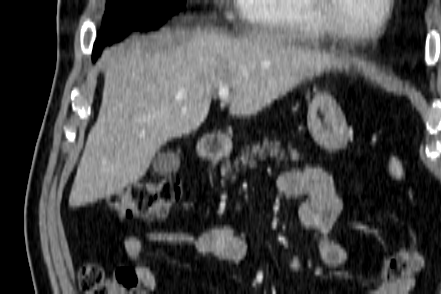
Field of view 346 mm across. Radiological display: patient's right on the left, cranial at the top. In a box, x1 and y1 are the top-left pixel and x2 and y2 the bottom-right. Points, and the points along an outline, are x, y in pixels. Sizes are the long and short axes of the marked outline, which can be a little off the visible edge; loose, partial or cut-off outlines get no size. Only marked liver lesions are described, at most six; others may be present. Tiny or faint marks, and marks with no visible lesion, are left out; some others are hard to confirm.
CT of the liver, portal venous phase, coronal reformatted image, abdominal window (level 50, width 350 HU).
There is a hypoattenuating lesion in the left lobe. Its attenuation is about 70 HU; the adjacent liver is about 90 HU. It lies at (221, 70).